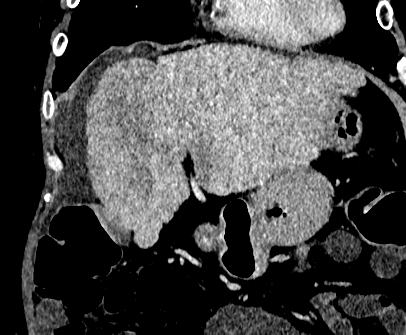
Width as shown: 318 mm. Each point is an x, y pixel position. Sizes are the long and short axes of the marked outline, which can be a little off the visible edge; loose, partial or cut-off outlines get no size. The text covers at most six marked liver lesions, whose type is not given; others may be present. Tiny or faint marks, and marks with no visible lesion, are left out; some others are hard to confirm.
CT of the upper abdomen with intravenous contrast, portal venous phase, coronal reconstruction, liver window.
Findings: Two marked liver lesions are seen on this plane. (1) Large mildly hypoattenuating lesion, in the liver, at (124, 103). (2) Hypoattenuating mass lesion in the left lobe, at (205, 158). Lesion 1's attenuation is about 55 HU; the adjacent liver is about 70 HU. It could be a cluster of lesions or two adjacent lesions that have merged.
Summary: Two liver lesions on this plane.